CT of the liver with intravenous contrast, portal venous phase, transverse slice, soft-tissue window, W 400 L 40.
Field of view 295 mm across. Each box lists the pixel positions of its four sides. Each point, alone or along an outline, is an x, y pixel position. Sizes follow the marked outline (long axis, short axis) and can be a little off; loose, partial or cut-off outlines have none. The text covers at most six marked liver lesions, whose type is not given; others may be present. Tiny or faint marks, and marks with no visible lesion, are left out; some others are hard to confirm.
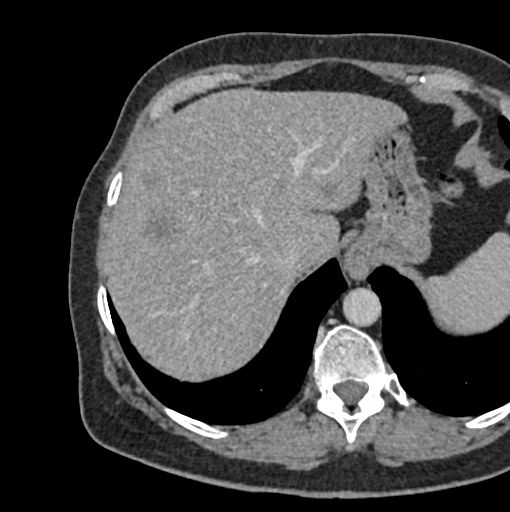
This slice shows three marked liver lesions. (1) Rounded hypoattenuating lesion, 23 by 22 mm, in the right hepatic lobe, outline (162, 207) (167, 207) (176, 214) (180, 220) (182, 231) (179, 236) (171, 242) (154, 243) (144, 235) (143, 225) (147, 213) (153, 209). (2) 13 by 12 mm hypoattenuating lesion in the left liver lobe, outline (326, 181) (334, 183) (338, 188) (338, 195) (332, 202) (325, 201) (319, 194) (320, 185). (3) 11 by 9 mm hypoattenuating lesion in the right lobe, outline (145, 173) (153, 174) (158, 178) (158, 184) (155, 188) (147, 188) (142, 183) (141, 176). Lesion 1 measures about 50 HU against about 75 HU in the liver around it.